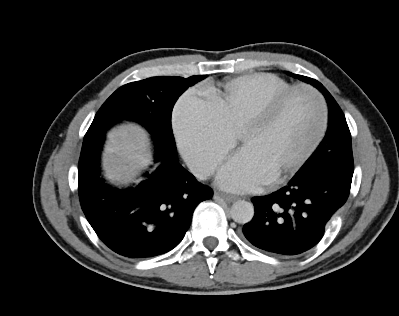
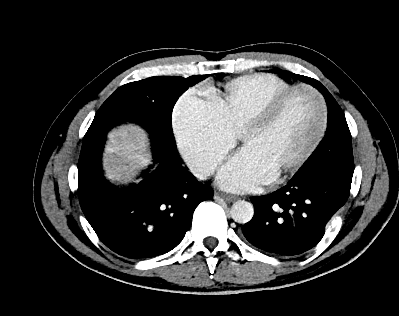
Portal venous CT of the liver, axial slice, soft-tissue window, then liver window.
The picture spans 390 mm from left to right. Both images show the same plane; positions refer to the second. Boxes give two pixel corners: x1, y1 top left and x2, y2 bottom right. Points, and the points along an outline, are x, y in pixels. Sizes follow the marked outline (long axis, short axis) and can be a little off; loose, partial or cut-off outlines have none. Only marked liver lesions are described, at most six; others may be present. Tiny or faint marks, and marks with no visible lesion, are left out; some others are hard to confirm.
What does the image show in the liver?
This slice shows a hypoattenuating mass lesion mostly in the right hepatic lobe. This slice passes near its upper end.
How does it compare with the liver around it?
It measures about 80 HU against about 100 HU in the liver around it.
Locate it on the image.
Location on the image: (127, 148).